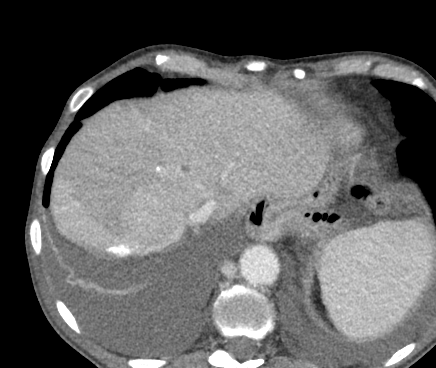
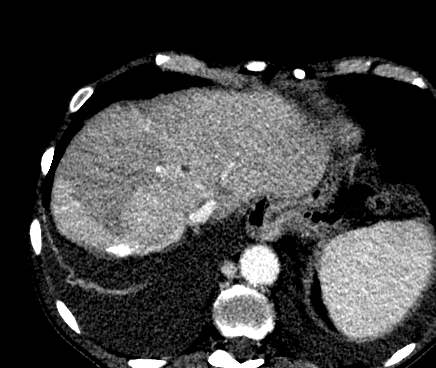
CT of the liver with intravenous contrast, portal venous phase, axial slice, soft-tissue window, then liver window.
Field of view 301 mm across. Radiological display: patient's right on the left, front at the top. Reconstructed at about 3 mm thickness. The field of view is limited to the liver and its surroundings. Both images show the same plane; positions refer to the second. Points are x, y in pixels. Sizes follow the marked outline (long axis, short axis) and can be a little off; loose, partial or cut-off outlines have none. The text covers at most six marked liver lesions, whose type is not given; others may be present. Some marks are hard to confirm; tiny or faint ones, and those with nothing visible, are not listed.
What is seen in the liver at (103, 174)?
Large lobulated faintly hypoattenuating mass mostly in the right hepatic lobe. It measures about 90 HU against about 105 HU in the liver around it. Its outline is notched, as when neighboring lesions touch.
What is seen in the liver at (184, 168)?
Hypoattenuating lesion in the liver, about 4 mm. At this size it is too small to characterize.